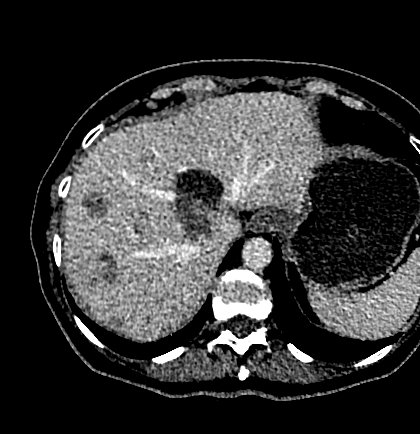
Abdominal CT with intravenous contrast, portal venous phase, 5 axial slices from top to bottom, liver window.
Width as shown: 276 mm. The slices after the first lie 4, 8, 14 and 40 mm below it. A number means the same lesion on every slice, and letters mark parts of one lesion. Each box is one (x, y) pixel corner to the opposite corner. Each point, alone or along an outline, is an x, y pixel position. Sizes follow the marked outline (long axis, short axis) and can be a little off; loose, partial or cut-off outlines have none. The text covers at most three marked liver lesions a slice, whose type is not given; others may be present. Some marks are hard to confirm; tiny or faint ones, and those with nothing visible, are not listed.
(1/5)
This slice shows three marked liver lesions. (1) Hypoattenuating mass, 47 by 31 mm, in the liver, within (172, 170) to (222, 241). (2) 19 by 15 mm hypoattenuating lesion in the right lobe, within (98, 255) to (119, 281). (3) Rounded poorly enhancing, hypoattenuating lesion, 16 by 14 mm, in the right liver lobe, within (83, 194) to (106, 215). Lesion 1 is hypoattenuating to the liver parenchyma by about 65 HU (40 versus 105 HU). It enhances only in part, measuring from about -5 to 75 HU.
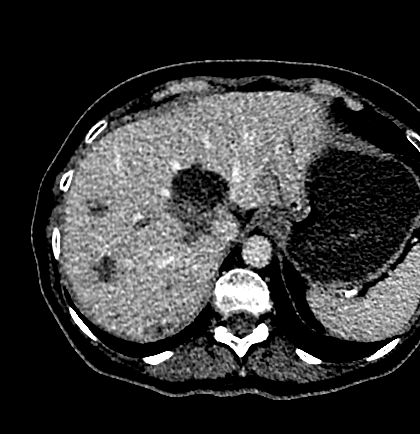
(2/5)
Five marked liver lesions are seen on this slice. (1) 53 by 37 mm hypoattenuating lesion in the liver, within (168, 164) to (227, 243). (2) Round hypoattenuating, poorly enhancing focal lesion, 19 by 17 mm, in the right liver lobe, within (93, 255) to (119, 282). (3) Hypoattenuating, poorly enhancing focal lesion, 16 by 12 mm, in the right lobe, within (85, 198) to (107, 216). Lesion 1's attenuation is about 30 HU; the adjacent liver is about 105 HU. It is partially enhancing.
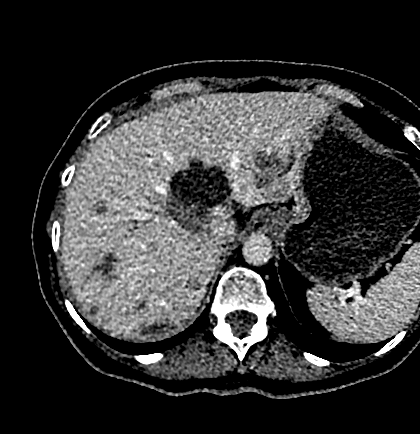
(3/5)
At least six marked liver lesions are seen on this slice. (1) Hypoattenuating mass lesion, 51 by 40 mm, in the liver, within (166, 160) to (230, 237). (4) Hypoattenuating lesion mostly in the left hepatic lobe, at (268, 167). (2) 18 by 16 mm rounded poorly enhancing, hypoattenuating lesion in the right liver lobe, within (93, 254) to (116, 280). Lesion 1's attenuation is about 25 HU; the adjacent liver is about 105 HU. It is partially enhancing.
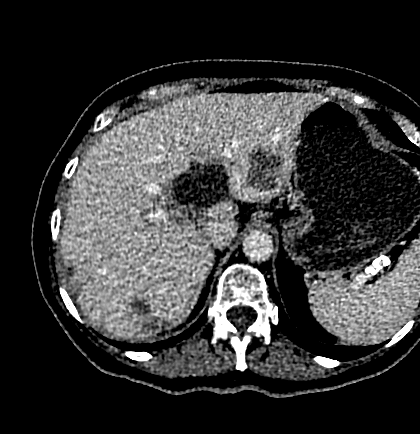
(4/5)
This slice shows four marked liver lesions. (1) Hypoattenuating lesion, 48 by 33 mm, in the liver, within (169, 161) to (229, 231). (4) Round poorly enhancing, hypoattenuating focal lesion, 29 by 25 mm, mainly in the left lobe, within (247, 148) to (283, 190). (5) Poorly enhancing, hypoattenuating focal lesion, 14 by 11 mm, in the right lobe, toward the back, within (130, 298) to (149, 315). Lesion 1's attenuation is about 25 HU; the adjacent liver is about 100 HU. It is partially enhancing.
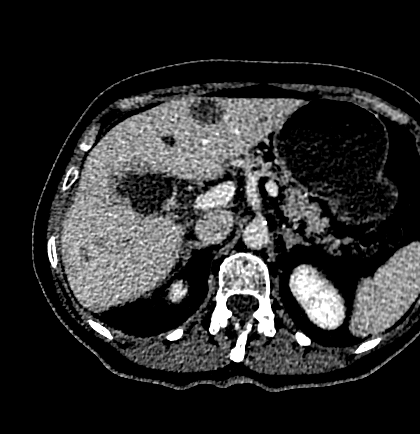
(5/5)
(6) This slice shows a poorly enhancing, hypoattenuating lesion mainly in the left lobe, about 22 by 18 mm. It is hypoattenuating to the liver parenchyma by about 65 HU (40 versus 105 HU). Its bounding box is (190, 97) to (223, 124).
Impression: The scan holds more than 15 marked liver lesions in both lobes. The largest spans 43 mm transverse, 55 mm anteroposterior and 38 mm craniocaudal, volume about 32 mL.